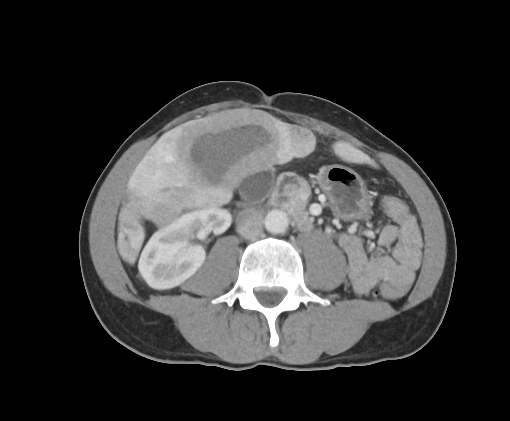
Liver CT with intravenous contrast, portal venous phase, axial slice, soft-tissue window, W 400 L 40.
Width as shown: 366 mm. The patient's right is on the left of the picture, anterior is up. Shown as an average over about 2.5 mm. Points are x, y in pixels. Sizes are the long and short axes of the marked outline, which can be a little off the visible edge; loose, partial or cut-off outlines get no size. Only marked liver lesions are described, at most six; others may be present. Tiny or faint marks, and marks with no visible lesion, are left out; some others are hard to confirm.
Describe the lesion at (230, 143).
Hypoattenuating lesion in the liver, about 74 x 48 mm. It is partially enhancing, ranging from about 30 to 95 HU.
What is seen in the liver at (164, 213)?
Mass lesion in the right lobe. It is larger on the slices above. It may consist of adjoining lesions.